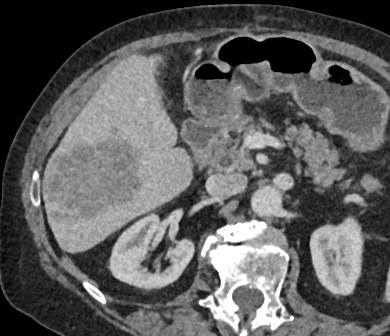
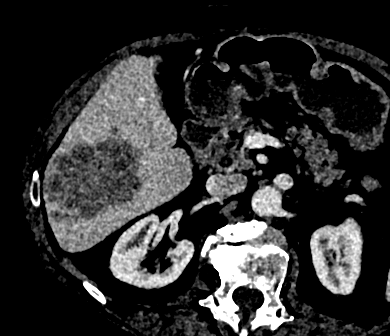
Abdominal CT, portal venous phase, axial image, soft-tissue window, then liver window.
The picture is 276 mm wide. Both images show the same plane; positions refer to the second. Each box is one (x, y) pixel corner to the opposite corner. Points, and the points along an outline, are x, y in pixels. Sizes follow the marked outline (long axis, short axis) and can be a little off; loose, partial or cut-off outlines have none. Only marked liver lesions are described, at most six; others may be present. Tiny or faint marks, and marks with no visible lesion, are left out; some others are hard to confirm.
On this image: Ovoid hypoattenuating mass lesion in the right lobe, about 77 by 53 mm. Its attenuation is about 65 HU; the adjacent liver is about 110 HU. Outline: 117,138 127,140 140,151 139,171 142,184 137,195 129,201 109,205 91,217 69,216 55,218 53,213 58,210 58,207 47,199 45,192 47,172 52,159 56,155 65,153 80,143 85,143 92,146 100,142.
Conclusion: Ovoid hypoattenuating mass lesion in the right lobe, up to 7.7 cm here.